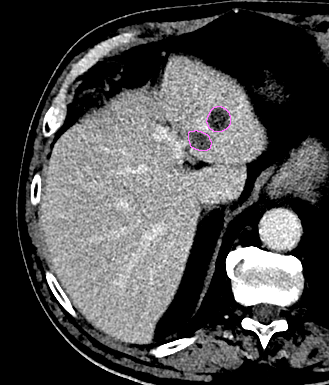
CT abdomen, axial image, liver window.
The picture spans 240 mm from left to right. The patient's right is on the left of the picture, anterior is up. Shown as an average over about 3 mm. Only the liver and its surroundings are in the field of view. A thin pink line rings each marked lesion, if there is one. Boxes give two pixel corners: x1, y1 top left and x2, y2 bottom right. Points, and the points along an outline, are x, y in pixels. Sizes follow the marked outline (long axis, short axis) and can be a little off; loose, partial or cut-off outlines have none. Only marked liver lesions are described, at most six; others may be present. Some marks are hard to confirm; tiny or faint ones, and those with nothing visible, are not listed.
Description: Two marked liver lesions are seen on this slice. (1) 18 by 16 mm round hypoattenuating lesion in the left lobe, at (219, 119). (2) 18 by 12 mm ovoid hypoattenuating lesion in the liver, at (198, 140). Lesion 1 is hypoattenuating to the liver parenchyma by about 70 HU (15 versus 85 HU). It is well circumscribed.
IMPRESSION: Two liver lesions, the largest 1.8 cm on this slice.